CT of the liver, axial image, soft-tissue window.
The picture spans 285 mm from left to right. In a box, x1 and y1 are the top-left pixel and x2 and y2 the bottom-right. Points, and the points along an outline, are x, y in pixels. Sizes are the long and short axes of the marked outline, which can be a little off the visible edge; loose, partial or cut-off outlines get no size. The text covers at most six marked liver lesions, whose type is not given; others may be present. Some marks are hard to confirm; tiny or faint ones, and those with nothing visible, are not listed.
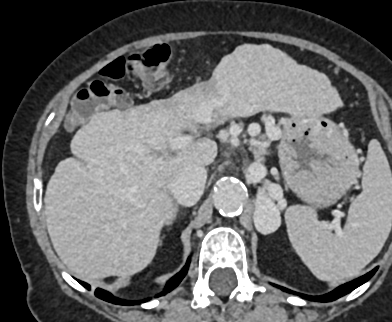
Description: A hypoattenuating lesion is seen in the left hepatic lobe, subcapsular. It measures about 80 HU against about 125 HU in the liver around it. It lies at (208, 89).
Conclusion: Hypoattenuating lesion in the left hepatic lobe.